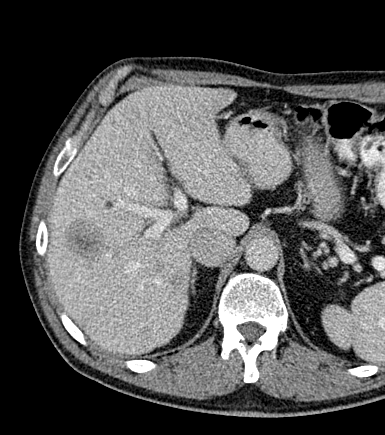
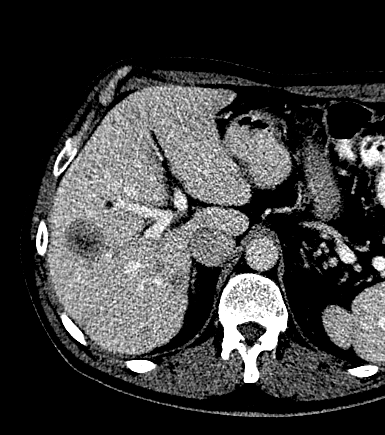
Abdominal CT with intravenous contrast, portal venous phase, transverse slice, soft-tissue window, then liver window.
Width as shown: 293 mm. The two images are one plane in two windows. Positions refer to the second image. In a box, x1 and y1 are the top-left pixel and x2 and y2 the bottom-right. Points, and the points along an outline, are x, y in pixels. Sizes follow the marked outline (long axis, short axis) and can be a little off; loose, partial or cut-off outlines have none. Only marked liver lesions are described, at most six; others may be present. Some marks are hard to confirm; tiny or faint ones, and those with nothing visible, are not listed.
This slice shows at least three marked liver lesions. (1) 34 by 27 mm hypoattenuating mass lesion in the right hepatic lobe, within x1=65 y1=219 x2=104 y2=260. (2) Hypoattenuating lesion, 12 by 10 mm, in the right hepatic lobe, posteriorly, within x1=170 y1=273 x2=184 y2=286. (3) Hypoattenuating lesion, 6 mm, in the right hepatic lobe, within x1=106 y1=201 x2=112 y2=208. Lesion 3 is too small to characterize. Lesion 1 measures about 70 HU against about 110 HU in the liver around it.